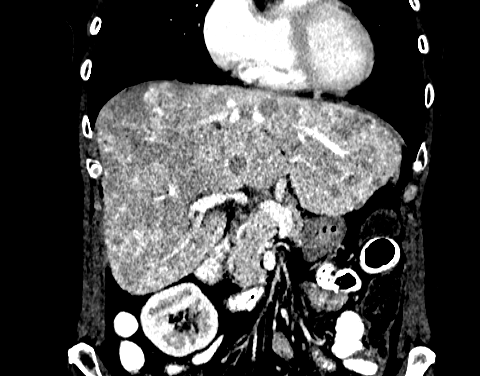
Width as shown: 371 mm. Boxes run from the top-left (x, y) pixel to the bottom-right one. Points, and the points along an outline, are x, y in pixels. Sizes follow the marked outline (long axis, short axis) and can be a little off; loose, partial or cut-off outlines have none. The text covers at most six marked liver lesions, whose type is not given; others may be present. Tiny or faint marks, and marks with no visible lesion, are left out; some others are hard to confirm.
Portal venous abdominal CT, coronal reformatted image, narrow liver window (level 100, width 160 HU).
{"findings": "This plane shows at least six marked areas, which belong to at least five liver lesions. (1a) Hypoattenuating part in the left liver lobe, at (348, 123). (1b) Faintly hypoattenuating part in the left hepatic lobe, at (358, 163). (2) 17 x 16 mm hypoattenuating lesion in the left liver lobe, within (258, 98) to (279, 117). (3) 16 x 14 mm round hypoattenuating lesion in the liver, within (229, 155) to (246, 174). (4) 9 mm hypoattenuating lesion in the left lobe, within (241, 107) to (251, 117). (5) Hypoattenuating lesion, 9 mm, in the right hepatic lobe, within (111, 235) to (122, 245).", "appearance": "Part 1a measures about 105 HU against about 130 HU in the liver around it.", "impression": "Multiple liver lesions in both lobes. All are hypoattenuating to the liver."}